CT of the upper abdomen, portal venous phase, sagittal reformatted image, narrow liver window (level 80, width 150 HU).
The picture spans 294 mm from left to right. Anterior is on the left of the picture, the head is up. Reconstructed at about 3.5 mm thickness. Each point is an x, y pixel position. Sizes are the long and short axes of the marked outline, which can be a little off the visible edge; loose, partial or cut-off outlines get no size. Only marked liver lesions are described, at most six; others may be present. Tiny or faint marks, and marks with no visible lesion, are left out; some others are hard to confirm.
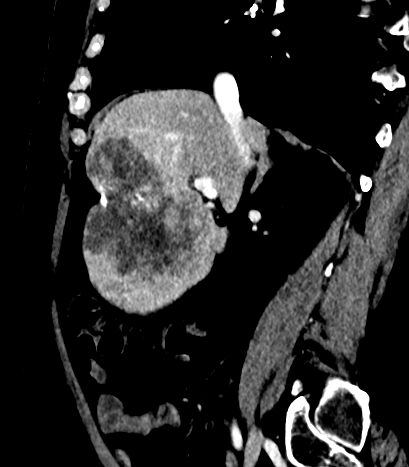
Description: This plane shows a large lobulated hypoattenuating mass in the liver. It is hypoattenuating to the liver parenchyma by about 45 HU (55 versus 100 HU). It is partially enhancing, ranging from about 30 to 95 HU. It may consist of adjoining lesions. Location on the image: (149, 236).
IMPRESSION: Large lobulated hypoattenuating mass in the liver.